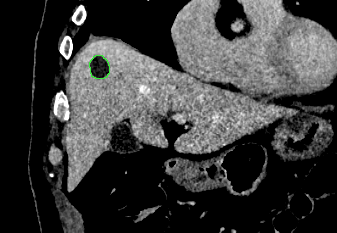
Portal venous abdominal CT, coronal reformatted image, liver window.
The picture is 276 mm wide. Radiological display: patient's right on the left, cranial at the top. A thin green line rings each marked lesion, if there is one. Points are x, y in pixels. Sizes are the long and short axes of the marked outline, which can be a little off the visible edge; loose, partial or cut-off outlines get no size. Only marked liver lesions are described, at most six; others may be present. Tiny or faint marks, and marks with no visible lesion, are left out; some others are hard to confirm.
This plane shows a hypoattenuating focal lesion in the liver, about 1.9 x 1.5 cm. It is hypoattenuating to the liver parenchyma by about 105 HU (20 versus 125 HU). Its margin is well defined.